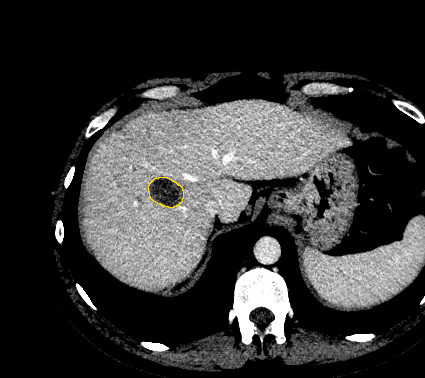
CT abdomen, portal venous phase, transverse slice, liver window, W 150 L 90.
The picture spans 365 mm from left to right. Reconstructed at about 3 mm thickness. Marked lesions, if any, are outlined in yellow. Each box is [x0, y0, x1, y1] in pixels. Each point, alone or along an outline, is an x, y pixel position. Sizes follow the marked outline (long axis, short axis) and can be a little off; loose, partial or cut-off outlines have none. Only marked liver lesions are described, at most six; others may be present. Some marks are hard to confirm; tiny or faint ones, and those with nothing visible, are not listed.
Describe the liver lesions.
There is a hypoattenuating, poorly enhancing mass mostly in the right hepatic lobe, measuring about 3.0 x 2.2 cm.
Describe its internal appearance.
Its attenuation is about 40 HU; the adjacent liver is about 110 HU.